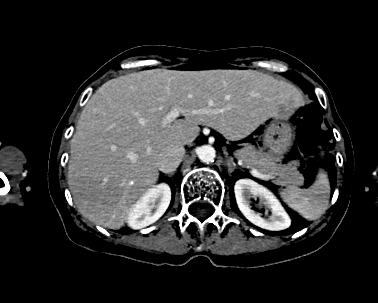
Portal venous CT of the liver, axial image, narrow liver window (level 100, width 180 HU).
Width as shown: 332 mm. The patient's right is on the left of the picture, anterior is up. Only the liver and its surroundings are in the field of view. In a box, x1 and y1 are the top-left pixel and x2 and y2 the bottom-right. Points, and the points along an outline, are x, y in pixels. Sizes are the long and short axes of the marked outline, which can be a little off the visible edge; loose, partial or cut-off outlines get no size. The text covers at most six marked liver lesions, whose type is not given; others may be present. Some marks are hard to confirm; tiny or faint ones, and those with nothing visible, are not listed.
On this image: This slice shows a faintly hypoattenuating focal lesion in the left lobe, about 17 x 11 mm. It measures about 95 HU against about 110 HU in the liver around it. Outline: 286,101 292,102 294,107 288,115 284,117 279,116 277,113 277,110.
Conclusion: Faintly hypoattenuating focal lesion, 1.7 cm, in the left lobe.